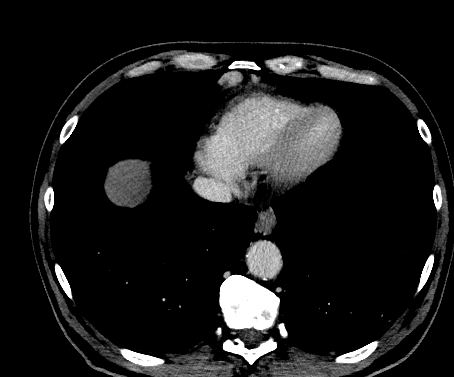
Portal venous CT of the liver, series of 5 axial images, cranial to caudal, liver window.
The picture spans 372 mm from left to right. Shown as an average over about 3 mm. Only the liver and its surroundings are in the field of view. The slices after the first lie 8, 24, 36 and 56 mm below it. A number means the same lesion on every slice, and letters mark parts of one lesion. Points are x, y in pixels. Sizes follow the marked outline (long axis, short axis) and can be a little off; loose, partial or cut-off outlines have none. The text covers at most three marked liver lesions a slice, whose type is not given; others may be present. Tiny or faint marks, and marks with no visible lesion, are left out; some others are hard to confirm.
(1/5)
(1) Hypoattenuating lesion in the right lobe. This slice passes near its upper end. Its attenuation is about 60 HU; the adjacent liver is about 120 HU. Location on the image: (125, 182).
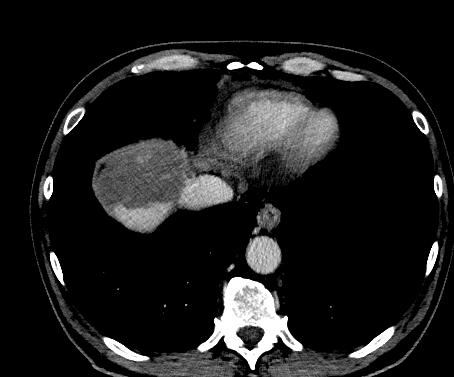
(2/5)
(1) A large poorly enhancing, hypoattenuating mass lesion is seen mostly in the right hepatic lobe. It measures about 55 HU against about 105 HU in the liver around it. Location on the image: (156, 176).
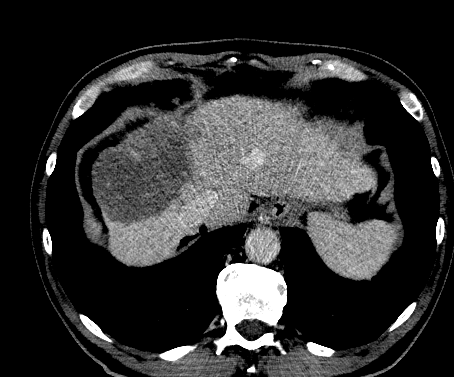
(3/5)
(1) A poorly enhancing, hypoattenuating lesion is seen mostly in the right hepatic lobe, subcapsular; it measures about 105 by 67 mm on this slice. It is hypoattenuating to the liver parenchyma by about 50 HU (55 versus 105 HU).
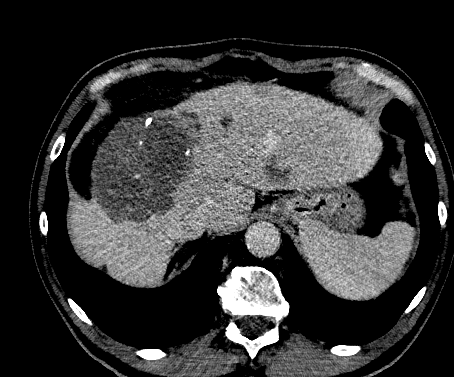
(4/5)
Four focal liver lesions are marked on this slice. (1) 111 by 73 mm hypoattenuating lesion mainly in the right lobe, abutting the liver capsule, at (136, 177). (2) 25 by 20 mm hypoattenuating, poorly enhancing lesion in the left hepatic lobe, at (277, 173). (3) Hypoattenuating lesion, in the left hepatic lobe, at (262, 90). This slice passes near its upper end. Lesion 1 is hypoattenuating to the liver parenchyma by about 50 HU (50 versus 100 HU). A markedly hyperattenuating focus of over 500 HU lies within it.
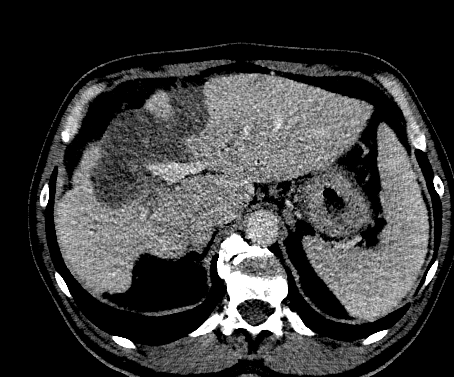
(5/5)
(1) This slice shows a lobulated poorly enhancing, hypoattenuating mass mostly in the right hepatic lobe, about 122 by 61 mm overall. Its attenuation is about 45 HU; the adjacent liver is about 100 HU. Its outline is notched, as when neighboring lesions touch.
Conclusion: These slices show four marked liver lesions in both lobes.